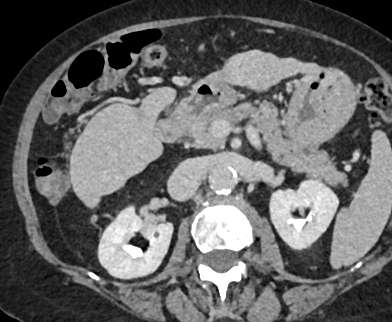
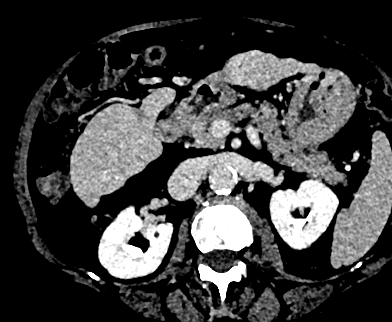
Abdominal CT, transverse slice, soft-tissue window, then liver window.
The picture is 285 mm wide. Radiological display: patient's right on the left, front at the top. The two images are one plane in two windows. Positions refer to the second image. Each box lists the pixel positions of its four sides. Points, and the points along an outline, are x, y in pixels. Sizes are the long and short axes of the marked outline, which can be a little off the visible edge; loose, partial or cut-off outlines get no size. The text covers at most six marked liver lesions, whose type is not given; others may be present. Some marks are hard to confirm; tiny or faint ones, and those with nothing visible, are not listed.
There is a hypoattenuating focal lesion in the liver. Location on the image: (140, 115).